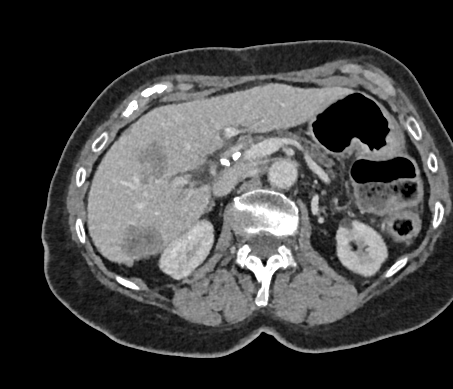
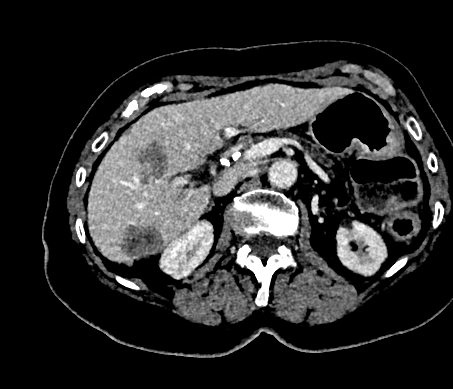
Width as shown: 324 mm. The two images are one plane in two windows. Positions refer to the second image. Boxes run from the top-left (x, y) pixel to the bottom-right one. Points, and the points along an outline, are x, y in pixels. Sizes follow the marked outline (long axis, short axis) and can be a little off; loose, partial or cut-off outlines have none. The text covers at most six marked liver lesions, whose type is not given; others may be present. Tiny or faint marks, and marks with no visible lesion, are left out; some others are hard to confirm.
Portal venous CT of the liver, transverse slice, soft-tissue window, then liver window.
- Findings: Two marked liver lesions are seen on this slice. (1) 31 by 22 mm ovoid poorly enhancing, hypoattenuating mass lesion in the right hepatic lobe, outline 129,226 154,227 161,235 161,246 154,252 147,255 131,255 124,252 121,248 121,243 124,232. (2) Ovoid hypoattenuating lesion, 31 by 23 mm, in the right liver lobe, outline 152,142 157,142 162,146 167,156 167,169 160,177 151,179 144,183 140,178 141,167 137,160 137,153 141,147.
- Appearance: Lesion 1 is hypoattenuating to the liver parenchyma by about 50 HU (55 versus 105 HU).
- Impression: Two liver lesions in the right lobe, the largest 3.1 cm on this slice.